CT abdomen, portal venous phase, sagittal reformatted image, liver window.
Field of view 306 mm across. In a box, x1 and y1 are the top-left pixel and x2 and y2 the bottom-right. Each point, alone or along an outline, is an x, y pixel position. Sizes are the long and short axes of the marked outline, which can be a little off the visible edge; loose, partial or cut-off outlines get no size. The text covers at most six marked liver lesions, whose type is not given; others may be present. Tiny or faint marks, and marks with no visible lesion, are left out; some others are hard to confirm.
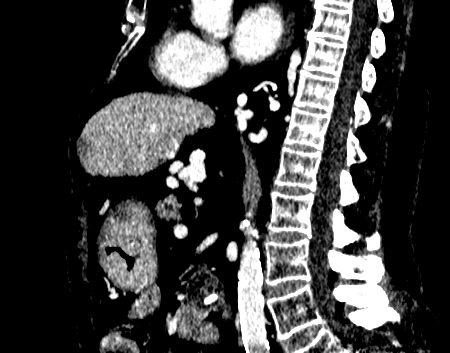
{"findings": "There is a hypoattenuating lesion in the left liver lobe, subcapsular, measuring about 7 mm.", "position": "Its edge follows 81,140 85,141 87,144 86,148 78,148 78,143.", "impression": "Hypoattenuating lesion in the left liver lobe, up to 7 mm here."}